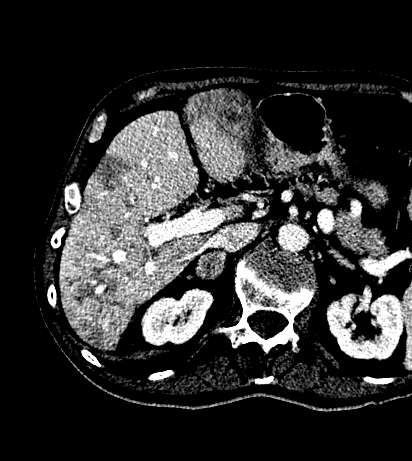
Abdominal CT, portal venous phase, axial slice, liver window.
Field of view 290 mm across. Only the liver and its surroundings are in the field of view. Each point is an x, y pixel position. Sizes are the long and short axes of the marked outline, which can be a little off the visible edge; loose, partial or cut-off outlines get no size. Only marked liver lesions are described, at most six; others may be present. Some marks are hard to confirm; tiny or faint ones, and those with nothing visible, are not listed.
- Findings: This slice shows five marked areas, which belong to four liver lesions. (1) Round hypoattenuating focal lesion in the right lobe, toward the front, at (110, 173). This slice passes near its upper end. (2) Hypoattenuating lesion, in the left lobe, at (237, 114). It is larger on the slices above. (3a) Hypoattenuating part, in the right hepatic lobe, at (86, 293). (3b) Hypoattenuating part, in the right lobe, posteriorly, at (93, 331). (4) Hypoattenuating lesion, 8 mm, in the right hepatic lobe, at (114, 231).
- Appearance: Lesion 1's attenuation is about 85 HU; the adjacent liver is about 125 HU.
- Impression: Multiple liver lesions in both lobes. All are hypoattenuating to the liver.